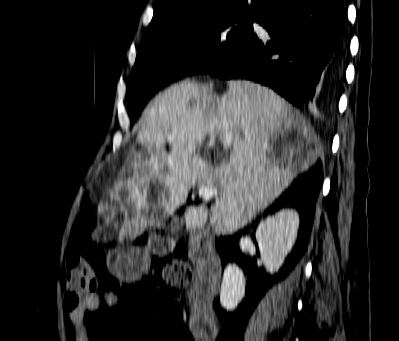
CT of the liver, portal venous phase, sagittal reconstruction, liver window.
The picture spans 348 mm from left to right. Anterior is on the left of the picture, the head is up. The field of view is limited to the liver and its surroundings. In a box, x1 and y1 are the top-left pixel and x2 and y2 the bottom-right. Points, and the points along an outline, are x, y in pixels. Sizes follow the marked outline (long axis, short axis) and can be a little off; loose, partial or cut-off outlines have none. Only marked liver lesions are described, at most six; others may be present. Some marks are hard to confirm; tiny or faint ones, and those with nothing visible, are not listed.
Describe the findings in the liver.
There are six marked areas on this plane; they are parts of five liver lesions. (1a) Hypoattenuating part, 94 x 59 mm overall, in the liver, outline 132,143 142,143 146,146 152,174 160,175 167,183 168,197 164,203 167,219 160,225 149,225 131,237 104,242 95,240 96,229 105,222 99,198 114,185 115,160 129,149. (2) Poorly enhancing, hypoattenuating lesion, 50 x 43 mm, in the right liver lobe, toward the back, outline 292,115 297,115 302,134 308,140 311,140 314,146 311,162 304,165 300,171 277,168 266,156 266,149 274,132 281,123 286,123 287,120 290,120. (1b) Lobulated hypoattenuating part in the liver, at (216, 149). (3) Rounded hypoattenuating lesion, 15 x 14 mm, in the liver, subcapsular, outline 215,80 225,80 225,82 227,83 227,91 225,93 222,93 221,96 218,96 218,94 214,93 213,91 213,83 215,82. (4) 8 x 6 mm hypoattenuating lesion in the liver, outline 190,97 193,97 193,99 195,100 195,105 189,105. (5) Hypoattenuating focal lesion, 8 x 6 mm, in the liver, outline 165,143 169,143 170,151 165,151. Lesions 4 and 5 are too small to characterize.
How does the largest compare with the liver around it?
Part 1a is hypoattenuating to the liver parenchyma by about 30 HU (55 versus 85 HU). It enhances only in part, measuring from about 20 to 80 HU. It may consist of adjoining lesions.